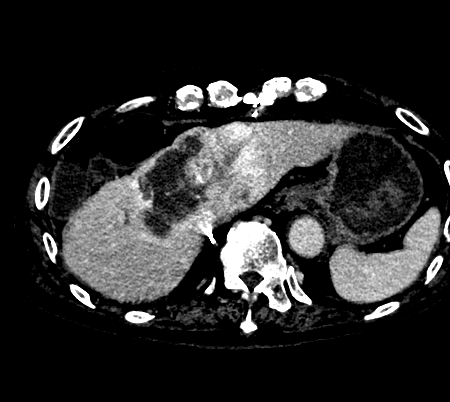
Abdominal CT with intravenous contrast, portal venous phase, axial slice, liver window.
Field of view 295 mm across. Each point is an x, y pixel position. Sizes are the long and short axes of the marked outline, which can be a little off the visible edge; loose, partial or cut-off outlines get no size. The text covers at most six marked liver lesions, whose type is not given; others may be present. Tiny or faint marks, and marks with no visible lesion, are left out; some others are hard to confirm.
On this image: This slice shows a lesion with heterogeneous enhancement in the liver, abutting the liver capsule, about 96 by 65 mm. It is partially enhancing, ranging from about 35 to 195 HU.
Summary: Lesion with heterogeneous enhancement in the liver, 9.6 cm on this slice.